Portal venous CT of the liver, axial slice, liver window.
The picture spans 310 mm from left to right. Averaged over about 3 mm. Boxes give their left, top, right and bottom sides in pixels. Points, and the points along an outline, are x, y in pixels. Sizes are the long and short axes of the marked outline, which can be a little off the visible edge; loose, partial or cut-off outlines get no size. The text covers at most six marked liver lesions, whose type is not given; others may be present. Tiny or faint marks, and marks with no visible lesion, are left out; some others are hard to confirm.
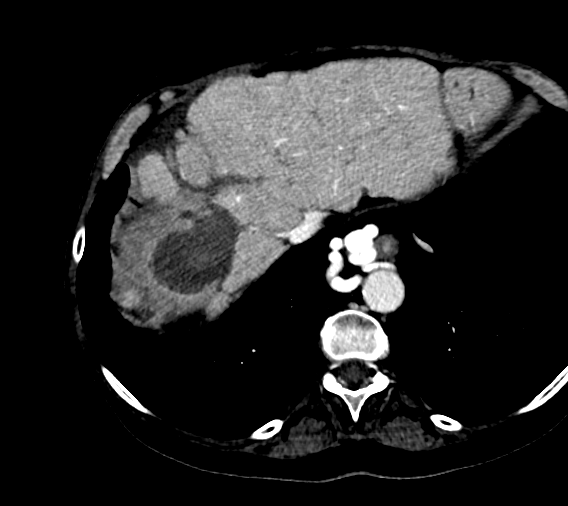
- Findings: Hypoattenuating, poorly enhancing mass lesion in the right liver lobe, about 54 by 37 mm.
- Appearance: Its attenuation is about 45 HU; the adjacent liver is about 105 HU. Its margin is well defined.
- Position: left=150, top=208, right=238, bottom=293.
- Impression: Hypoattenuating, poorly enhancing mass lesion in the right liver lobe, 5.4 cm on this slice.